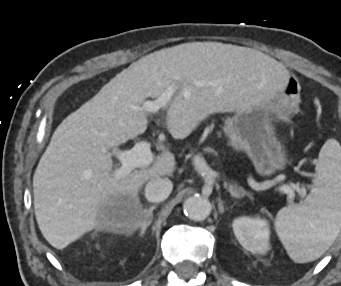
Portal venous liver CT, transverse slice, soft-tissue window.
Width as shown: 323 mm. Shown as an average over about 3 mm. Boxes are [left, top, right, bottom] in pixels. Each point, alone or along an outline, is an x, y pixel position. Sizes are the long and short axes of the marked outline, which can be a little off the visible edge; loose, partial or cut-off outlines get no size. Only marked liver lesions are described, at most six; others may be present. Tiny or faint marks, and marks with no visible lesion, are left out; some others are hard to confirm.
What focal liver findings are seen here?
This slice shows a hypoattenuating, poorly enhancing mass in the right hepatic lobe, toward the back, abutting the liver capsule, about 4.6 x 3.8 cm.
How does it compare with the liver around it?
It is hypoattenuating to the liver parenchyma by about 50 HU (40 versus 90 HU).
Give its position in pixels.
Outline: 118,192 129,193 133,195 136,198 140,210 144,216 143,221 131,231 128,232 104,228 100,226 96,220 96,214 99,205 108,195.